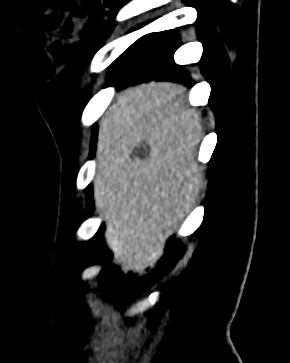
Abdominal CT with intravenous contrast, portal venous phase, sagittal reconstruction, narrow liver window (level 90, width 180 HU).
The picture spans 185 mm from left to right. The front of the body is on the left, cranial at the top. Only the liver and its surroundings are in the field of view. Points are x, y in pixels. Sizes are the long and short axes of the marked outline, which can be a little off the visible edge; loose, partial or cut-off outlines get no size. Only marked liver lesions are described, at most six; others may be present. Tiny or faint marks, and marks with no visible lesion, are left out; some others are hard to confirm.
- Findings: There is a hypoattenuating, poorly enhancing lesion in the right liver lobe, measuring about 16 by 12 mm.
- Appearance: Its attenuation is about 55 HU; the adjacent liver is about 105 HU.
- Impression: Hypoattenuating, poorly enhancing lesion, 1.6 cm, in the right liver lobe.